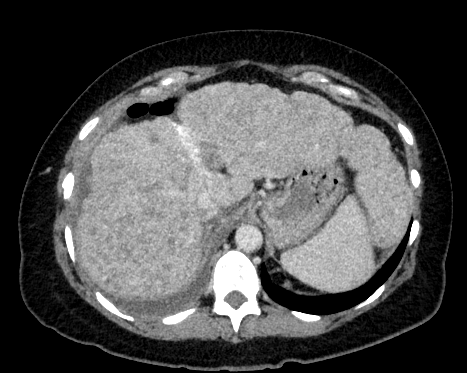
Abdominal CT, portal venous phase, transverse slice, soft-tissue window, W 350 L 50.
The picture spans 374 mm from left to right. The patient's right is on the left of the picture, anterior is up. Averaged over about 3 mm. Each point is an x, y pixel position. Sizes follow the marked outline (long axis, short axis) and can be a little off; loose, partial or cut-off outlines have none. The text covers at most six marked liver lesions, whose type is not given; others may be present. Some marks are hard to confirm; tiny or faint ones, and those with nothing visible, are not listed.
Findings: At least two marked liver lesions are seen on this slice. (1) Large mass lesion with heterogeneous enhancement mostly in the right hepatic lobe, at (130, 266). (2) 0.8 cm hypoattenuating lesion in the liver, at (153, 138). At this size, lesion 2 is too small to characterize. Lesion 1's outline is notched, as when neighboring lesions touch.
Conclusion: Multiple liver lesions.